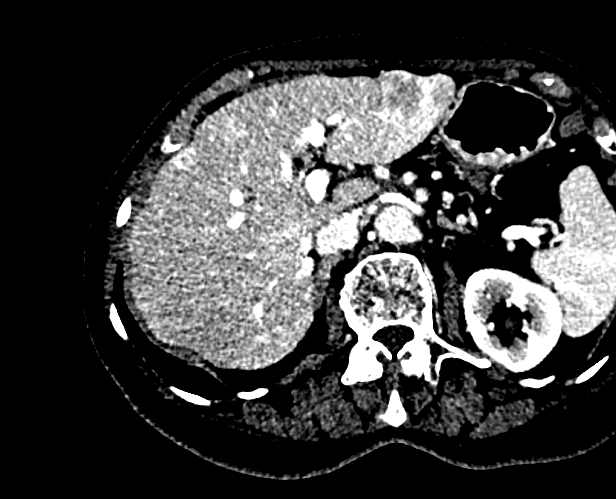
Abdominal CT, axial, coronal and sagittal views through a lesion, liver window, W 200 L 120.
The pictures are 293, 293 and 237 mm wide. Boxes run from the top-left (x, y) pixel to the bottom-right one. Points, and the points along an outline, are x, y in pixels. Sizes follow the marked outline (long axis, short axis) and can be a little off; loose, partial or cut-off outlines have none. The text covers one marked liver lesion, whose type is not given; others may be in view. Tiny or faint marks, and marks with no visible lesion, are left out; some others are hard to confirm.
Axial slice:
Heterogeneous lesion in the left hepatic lobe. Its attenuation is heterogeneous, from about 110 to 225 HU. Position: (407, 95).
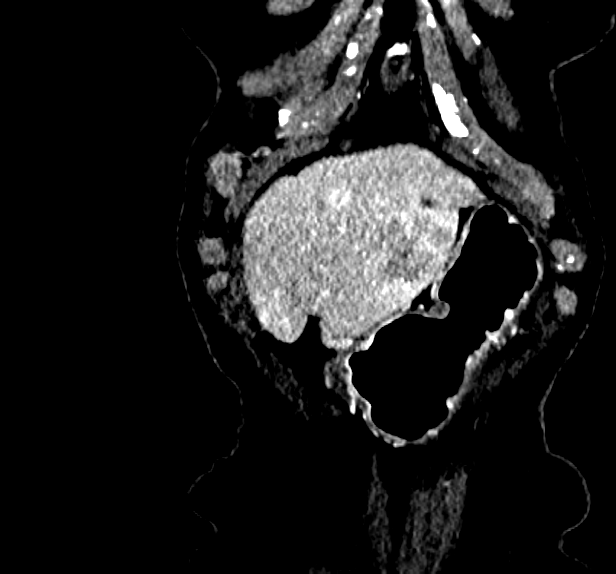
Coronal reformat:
Position: (409, 257).
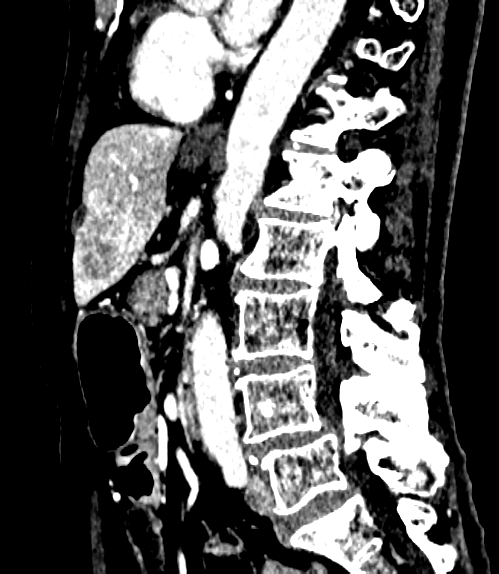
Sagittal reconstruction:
3.3 x 2.0 cm. Position: (79, 214) to (118, 281).
Summary: Heterogeneous lesion in the left hepatic lobe.